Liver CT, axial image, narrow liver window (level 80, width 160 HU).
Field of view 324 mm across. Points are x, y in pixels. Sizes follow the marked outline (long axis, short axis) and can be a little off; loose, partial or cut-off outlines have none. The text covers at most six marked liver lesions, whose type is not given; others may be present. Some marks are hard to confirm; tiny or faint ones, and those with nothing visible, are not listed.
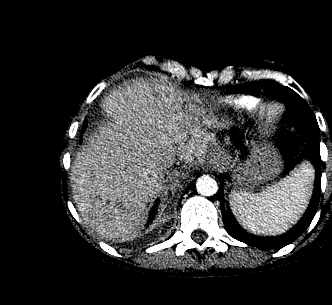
Findings: This slice shows a hypoattenuating lesion in the right lobe, about 3 mm. It is too small to characterize. Location on the image: (149, 175).
Summary: Hypoattenuating lesion, 3 mm, in the right lobe.